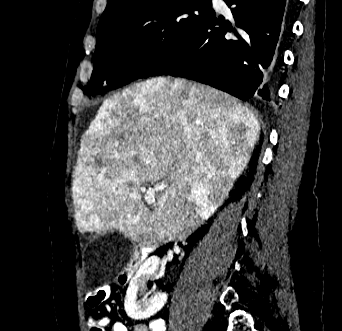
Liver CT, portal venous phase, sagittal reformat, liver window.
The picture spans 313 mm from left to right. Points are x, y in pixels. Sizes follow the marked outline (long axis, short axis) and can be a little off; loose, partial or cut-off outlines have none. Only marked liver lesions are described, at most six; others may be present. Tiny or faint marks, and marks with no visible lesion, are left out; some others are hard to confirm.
This plane shows at least five marked areas, which belong to at least three liver lesions. (1) Large lobulated hypoattenuating mass lesion in the liver, at (123, 125). (2a) Large hypoattenuating part, in the right lobe, at (213, 150). (2b) Oval hypoattenuating part, 2.8 x 1.9 cm, in the right hepatic lobe, toward the back, at (237, 132). (2c) Hypoattenuating part, in the right liver lobe, at (192, 117). (3) Hypoattenuating lesion, 0.6 x 0.4 cm, in the liver, at (130, 184). At this size, lesion 3 is too small to characterize. Lesion 1 is hypoattenuating to the liver parenchyma by about 20 HU (110 versus 130 HU). Its outline is notched, as when neighboring lesions touch.